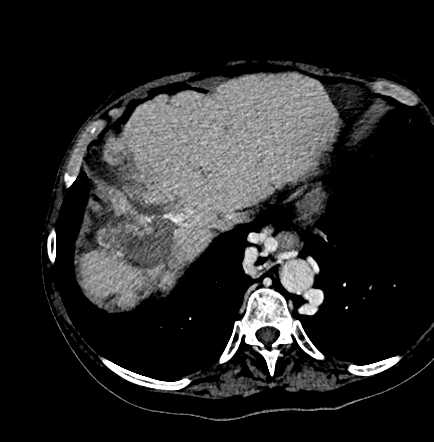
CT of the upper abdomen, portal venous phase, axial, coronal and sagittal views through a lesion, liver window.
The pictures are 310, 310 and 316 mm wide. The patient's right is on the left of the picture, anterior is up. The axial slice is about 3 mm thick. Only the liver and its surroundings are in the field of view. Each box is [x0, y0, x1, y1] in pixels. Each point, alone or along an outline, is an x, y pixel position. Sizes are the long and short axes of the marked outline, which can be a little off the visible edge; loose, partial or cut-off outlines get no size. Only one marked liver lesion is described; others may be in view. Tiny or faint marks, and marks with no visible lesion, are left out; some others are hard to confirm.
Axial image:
Oval poorly enhancing, hypoattenuating lesion in the right lobe, about 54 by 31 mm. Its attenuation is about 55 HU; the adjacent liver is about 85 HU. Location on the image: [99, 220, 172, 264].
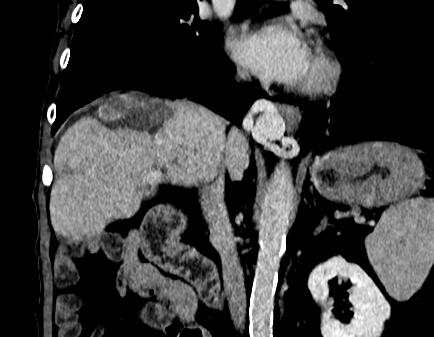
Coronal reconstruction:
53 by 23 mm. Its bounding box is [99, 97, 172, 128].
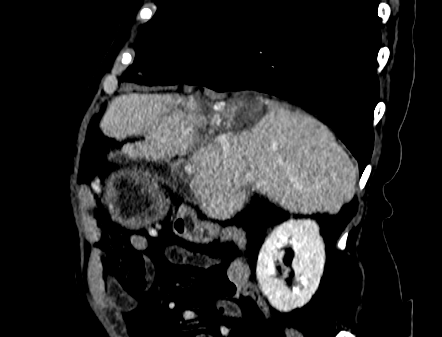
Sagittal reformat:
33 by 24 mm. Location on the image: [225, 97, 267, 128].
IMPRESSION: Oval poorly enhancing, hypoattenuating lesion in the right lobe.